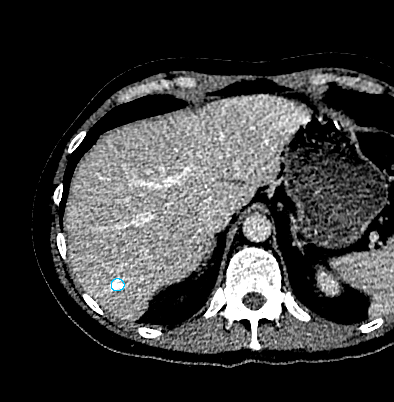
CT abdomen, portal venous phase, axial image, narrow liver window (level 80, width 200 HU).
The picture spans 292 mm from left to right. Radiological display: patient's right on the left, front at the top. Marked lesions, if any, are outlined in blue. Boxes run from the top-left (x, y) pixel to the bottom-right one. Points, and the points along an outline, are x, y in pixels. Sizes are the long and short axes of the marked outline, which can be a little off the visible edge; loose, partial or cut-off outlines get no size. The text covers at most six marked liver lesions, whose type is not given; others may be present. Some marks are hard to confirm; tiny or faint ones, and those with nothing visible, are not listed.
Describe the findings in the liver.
Markedly hyperattenuating focal lesion in the right lobe, toward the back, about 9 mm.